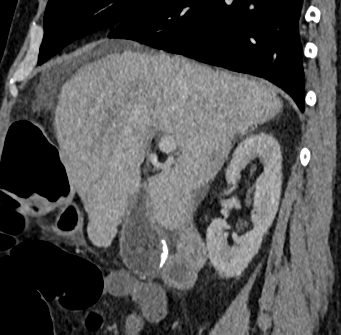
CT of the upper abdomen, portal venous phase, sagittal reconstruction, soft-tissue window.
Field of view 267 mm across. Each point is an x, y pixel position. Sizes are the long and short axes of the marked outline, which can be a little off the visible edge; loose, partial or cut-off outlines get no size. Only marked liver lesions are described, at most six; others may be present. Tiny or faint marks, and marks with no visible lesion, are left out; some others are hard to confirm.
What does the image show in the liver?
This plane shows at least two marked areas that join into one lesion outside it. (1a) Large part with heterogeneous contrast enhancement in the liver, at (116, 95). (1b) Hypoattenuating part, in the liver, at (99, 178).
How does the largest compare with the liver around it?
Part 1a could be a cluster of lesions or two adjacent lesions that have merged.